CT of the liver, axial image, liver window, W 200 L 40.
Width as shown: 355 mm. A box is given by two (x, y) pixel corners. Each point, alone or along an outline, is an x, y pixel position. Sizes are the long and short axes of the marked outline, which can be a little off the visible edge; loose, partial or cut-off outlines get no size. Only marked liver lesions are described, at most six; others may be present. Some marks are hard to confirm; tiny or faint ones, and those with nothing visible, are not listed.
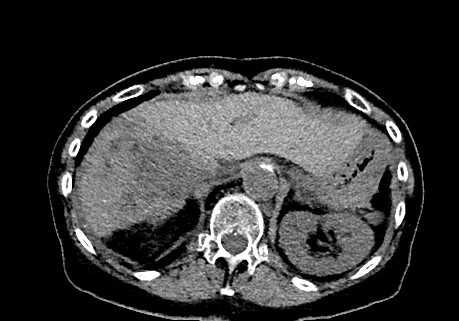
FINDINGS: There is a large lesion mostly in the right hepatic lobe. Location on the image: (156, 168).
Summary: Large lesion mostly in the right hepatic lobe on this slice.